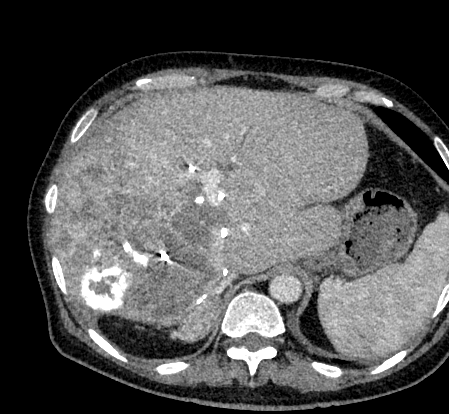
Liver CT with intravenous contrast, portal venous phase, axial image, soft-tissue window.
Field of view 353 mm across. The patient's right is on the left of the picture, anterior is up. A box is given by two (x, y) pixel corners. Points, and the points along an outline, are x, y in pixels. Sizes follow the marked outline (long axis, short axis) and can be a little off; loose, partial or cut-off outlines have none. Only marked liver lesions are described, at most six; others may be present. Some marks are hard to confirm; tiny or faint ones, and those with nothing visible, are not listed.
Description: There is a large lobulated heterogeneous lesion mostly in the right hepatic lobe. It may consist of adjoining lesions. A markedly hyperattenuating focus of over 300 HU lies within it at (106, 303). Position: (127, 269).
IMPRESSION: Large lobulated heterogeneous lesion mostly in the right hepatic lobe.